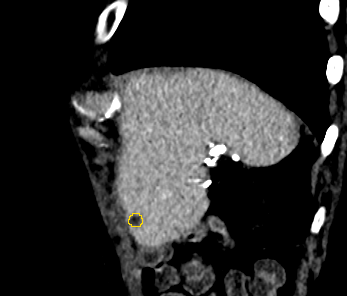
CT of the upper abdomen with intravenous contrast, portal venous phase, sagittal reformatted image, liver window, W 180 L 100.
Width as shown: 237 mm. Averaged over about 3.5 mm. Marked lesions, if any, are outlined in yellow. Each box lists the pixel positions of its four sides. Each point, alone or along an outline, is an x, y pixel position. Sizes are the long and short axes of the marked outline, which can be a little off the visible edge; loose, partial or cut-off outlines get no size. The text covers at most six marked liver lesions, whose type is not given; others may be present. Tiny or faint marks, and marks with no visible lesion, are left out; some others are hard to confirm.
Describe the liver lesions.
This plane shows a hypoattenuating lesion in the right lobe, about 9 mm. It is too small to characterize.